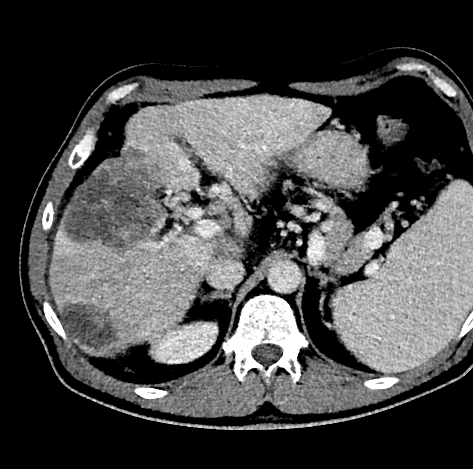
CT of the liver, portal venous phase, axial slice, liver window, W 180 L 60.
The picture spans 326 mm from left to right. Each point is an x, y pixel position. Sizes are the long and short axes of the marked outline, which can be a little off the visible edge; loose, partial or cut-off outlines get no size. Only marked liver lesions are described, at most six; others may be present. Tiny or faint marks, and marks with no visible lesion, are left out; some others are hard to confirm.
This slice shows two marked liver lesions. (1) Poorly enhancing, hypoattenuating mass lesion, 7.9 x 5.9 cm, mostly in the right hepatic lobe, abutting the liver capsule, at (118, 206). (2) Oval hypoattenuating lesion, 4.2 x 2.8 cm, in the right hepatic lobe, at (90, 326). Lesion 1 is hypoattenuating to the liver parenchyma by about 45 HU (40 versus 85 HU).